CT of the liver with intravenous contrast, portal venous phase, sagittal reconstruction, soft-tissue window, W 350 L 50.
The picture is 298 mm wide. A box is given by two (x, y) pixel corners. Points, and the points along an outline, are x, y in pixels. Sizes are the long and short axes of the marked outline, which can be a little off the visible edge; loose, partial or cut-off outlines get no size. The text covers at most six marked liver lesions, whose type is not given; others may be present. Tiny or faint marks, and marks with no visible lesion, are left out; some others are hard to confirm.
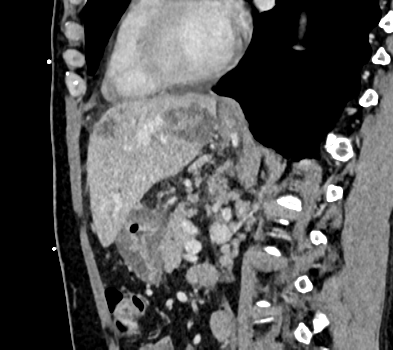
{"findings": "At least two marked liver lesions are seen on this plane. (1) Hypoattenuating lesion, 38 x 32 mm, in the left liver lobe, within (165, 102)-(213, 142). (2) Hypoattenuating, poorly enhancing lesion, 18 x 15 mm, in the left liver lobe, within (96, 116)-(117, 136).", "appearance": "Lesion 1 is hypoattenuating to the liver parenchyma by about 45 HU (50 versus 95 HU). It enhances only in part, measuring from about 20 to 90 HU.", "impression": "Multiple liver lesions in the left lobe, up to 3.8 cm here."}